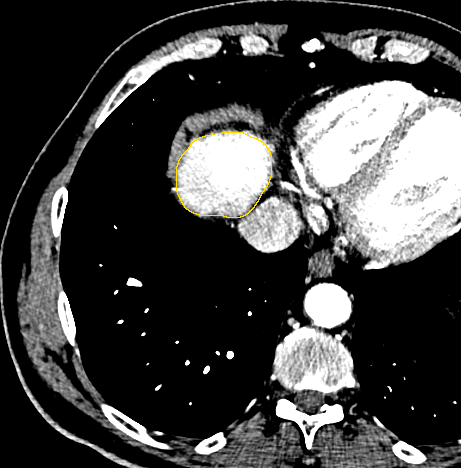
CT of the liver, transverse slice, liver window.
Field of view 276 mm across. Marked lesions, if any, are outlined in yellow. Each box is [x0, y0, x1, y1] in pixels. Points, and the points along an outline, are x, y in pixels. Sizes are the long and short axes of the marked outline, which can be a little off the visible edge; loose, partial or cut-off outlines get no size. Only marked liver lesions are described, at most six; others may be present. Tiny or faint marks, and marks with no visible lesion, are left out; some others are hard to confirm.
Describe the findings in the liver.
Rounded lesion in the liver, subcapsular, about 60 by 53 mm.
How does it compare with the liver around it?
It is heterogeneous.